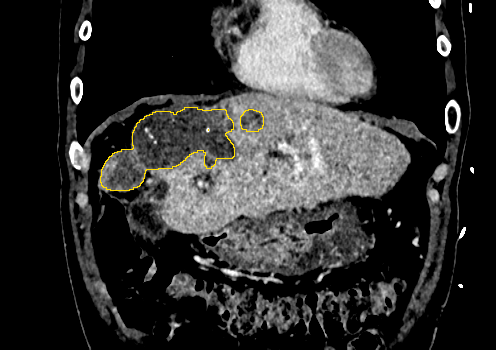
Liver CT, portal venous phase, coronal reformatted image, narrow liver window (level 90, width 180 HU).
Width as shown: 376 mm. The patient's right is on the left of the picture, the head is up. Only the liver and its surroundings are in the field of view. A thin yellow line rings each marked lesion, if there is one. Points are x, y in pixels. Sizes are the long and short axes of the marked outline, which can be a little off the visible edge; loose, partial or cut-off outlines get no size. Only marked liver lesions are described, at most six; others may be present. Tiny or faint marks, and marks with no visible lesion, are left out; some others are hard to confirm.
Two focal liver lesions are marked on this plane. (1) Hypoattenuating mass in the liver, subcapsular, 109 x 48 mm overall, at (162, 140). (2) Round hypoattenuating focal lesion, 18 x 17 mm, in the left hepatic lobe, at (251, 120). Lesion 1 measures about 50 HU against about 105 HU in the liver around it. It enhances only in part, measuring from about 25 to 85 HU. Its outline is notched, as when neighboring lesions touch.